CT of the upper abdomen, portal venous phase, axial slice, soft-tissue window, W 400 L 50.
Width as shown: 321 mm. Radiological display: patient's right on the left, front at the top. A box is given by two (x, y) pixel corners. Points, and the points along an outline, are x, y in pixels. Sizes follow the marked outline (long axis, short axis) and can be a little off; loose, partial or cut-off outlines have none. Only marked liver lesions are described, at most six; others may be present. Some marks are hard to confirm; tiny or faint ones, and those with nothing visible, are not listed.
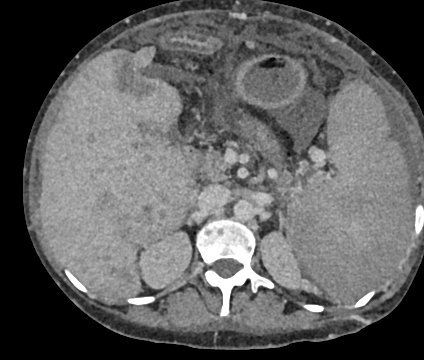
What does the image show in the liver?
This slice shows at least seven marked areas, which belong to at least six liver lesions. (1a) Hypoattenuating part, in the liver, at (131, 75). It is larger on the slices above. (2) Poorly enhancing, hypoattenuating lesion, in the liver, at (150, 132). (3) Hypoattenuating lesion in the right lobe, at (147, 215). (4) Poorly enhancing, hypoattenuating lesion, in the right liver lobe, toward the back, at (126, 275). (1b) Hypoattenuating part, in the right hepatic lobe, at (103, 199). It is larger on the slices above. (5) 6 mm hypoattenuating focal lesion in the right liver lobe, outline (160, 211) (163, 211) (165, 213) (165, 216) (163, 218) (160, 218) (158, 215). Lesion 5 is too small to characterize.
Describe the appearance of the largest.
Part 1a is hypoattenuating to the liver parenchyma by about 45 HU (50 versus 95 HU). It is partially enhancing, ranging from about 25 to 80 HU.